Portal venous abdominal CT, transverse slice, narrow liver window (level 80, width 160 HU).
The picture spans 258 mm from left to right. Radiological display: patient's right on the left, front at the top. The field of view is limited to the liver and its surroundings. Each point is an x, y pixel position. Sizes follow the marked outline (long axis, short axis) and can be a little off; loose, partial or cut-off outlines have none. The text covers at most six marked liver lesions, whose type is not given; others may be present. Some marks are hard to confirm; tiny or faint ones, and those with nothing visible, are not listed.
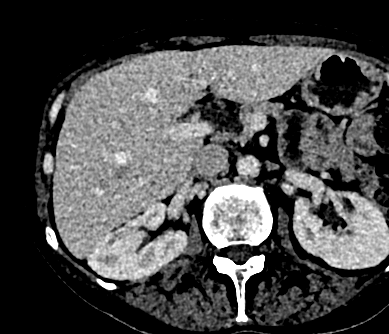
Hypoattenuating focal lesion in the right hepatic lobe, about 0.9 x 0.7 cm. Location on the image: (121, 172).